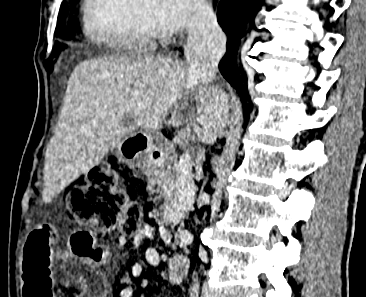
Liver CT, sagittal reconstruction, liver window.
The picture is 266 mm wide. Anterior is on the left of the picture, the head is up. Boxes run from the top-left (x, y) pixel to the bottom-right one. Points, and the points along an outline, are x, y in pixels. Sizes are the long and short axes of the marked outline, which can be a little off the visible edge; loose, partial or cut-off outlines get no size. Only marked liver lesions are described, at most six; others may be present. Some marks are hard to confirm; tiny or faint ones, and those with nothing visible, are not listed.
- Findings: This plane shows at least two marked liver lesions. (1) Hypoattenuating lesion, in the liver, at (187, 102). (2) Oval hypoattenuating lesion, 12 by 9 mm, in the left liver lobe, outline 128,111 130,111 132,114 134,121 130,126 124,126 122,120 124,114.
- Appearance: Lesion 1 is hypoattenuating to the liver parenchyma by about 30 HU (40 versus 70 HU).
- Impression: Multiple liver lesions.